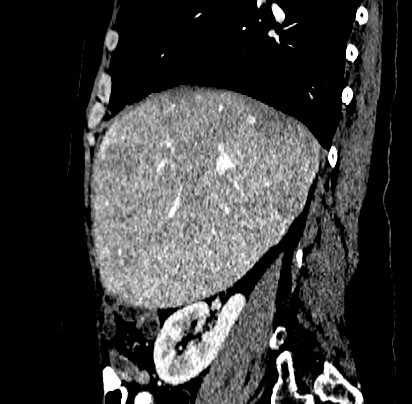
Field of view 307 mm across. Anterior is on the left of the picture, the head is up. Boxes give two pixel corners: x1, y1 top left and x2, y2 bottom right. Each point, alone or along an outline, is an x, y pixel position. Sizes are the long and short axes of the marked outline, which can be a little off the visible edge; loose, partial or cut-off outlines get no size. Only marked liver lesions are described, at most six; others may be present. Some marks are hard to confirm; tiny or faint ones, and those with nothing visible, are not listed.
Portal venous liver CT, sagittal reformat, liver window, W 160 L 80.
- Findings: At least two marked liver lesions are seen on this plane. (1) Slightly hypoattenuating lesion in the right lobe, toward the back, at (286, 198). (2) 29 by 27 mm mildly hypoattenuating lesion in the liver, outline 114,143 127,143 128,145 131,145 135,151 137,164 133,172 128,176 118,176 117,174 111,172 106,166 104,166 103,168 100,168 99,166 100,163 105,162 105,153 107,147 109,145 113,145.
- Appearance: Lesion 1 is hypoattenuating to the liver parenchyma by about 15 HU (85 versus 100 HU).
- Impression: Multiple liver lesions.